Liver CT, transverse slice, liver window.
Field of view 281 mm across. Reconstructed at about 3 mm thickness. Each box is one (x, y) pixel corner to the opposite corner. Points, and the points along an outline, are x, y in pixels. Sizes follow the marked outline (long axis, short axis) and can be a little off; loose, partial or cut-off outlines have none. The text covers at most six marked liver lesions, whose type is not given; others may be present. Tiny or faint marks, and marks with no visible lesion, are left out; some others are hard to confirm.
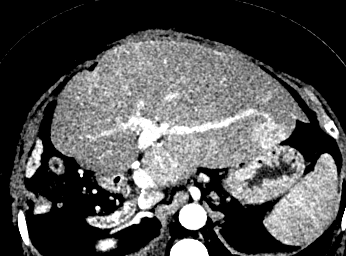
Description: This slice shows a hyperattenuating focal lesion in the liver. It measures about 105 HU against about 80 HU in the liver around it. Location on the image: (270, 135).
IMPRESSION: Hyperattenuating focal lesion in the liver.